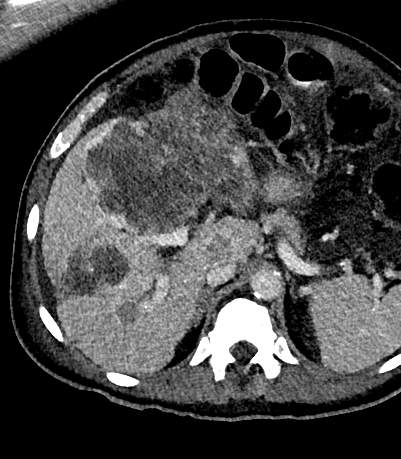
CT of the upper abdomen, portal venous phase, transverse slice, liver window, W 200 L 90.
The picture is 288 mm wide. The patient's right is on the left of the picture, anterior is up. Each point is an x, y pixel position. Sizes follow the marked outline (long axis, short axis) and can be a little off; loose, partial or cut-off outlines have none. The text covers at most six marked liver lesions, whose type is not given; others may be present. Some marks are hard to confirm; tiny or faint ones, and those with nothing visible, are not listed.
FINDINGS: This slice shows four marked areas, which belong to three liver lesions. (1a) Large hypoattenuating, poorly enhancing part, in the liver, at (156, 174). (2) 5.5 x 3.7 cm ovoid hypoattenuating, poorly enhancing mass in the right lobe, at (89, 269). (1b) Hypoattenuating part, in the liver, at (219, 251). (3) Rounded hypoattenuating focal lesion, in the right lobe, toward the back, at (128, 312). It is larger on the slices below. Part 1a's attenuation is about 55 HU; the adjacent liver is about 100 HU.
Conclusion: Multiple liver lesions in both lobes. All are hypoattenuating to the liver.